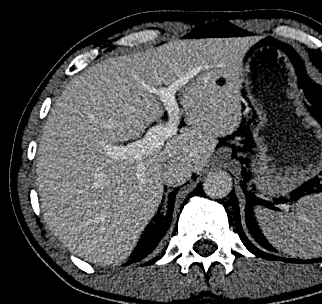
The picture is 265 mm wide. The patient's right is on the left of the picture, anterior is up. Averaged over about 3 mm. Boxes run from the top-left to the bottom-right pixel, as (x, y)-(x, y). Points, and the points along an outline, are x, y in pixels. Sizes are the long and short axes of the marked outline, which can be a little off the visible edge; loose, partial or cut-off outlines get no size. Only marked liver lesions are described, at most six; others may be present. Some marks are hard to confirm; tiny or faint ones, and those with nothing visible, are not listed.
CT of the liver, transverse slice, narrow liver window (level 100, width 200 HU).
Description: This slice shows a hypoattenuating lesion in the left lobe, about 9 mm. Location on the image: (216, 77)-(225, 85).
Summary: Hypoattenuating lesion in the left lobe, 9 mm on this slice.